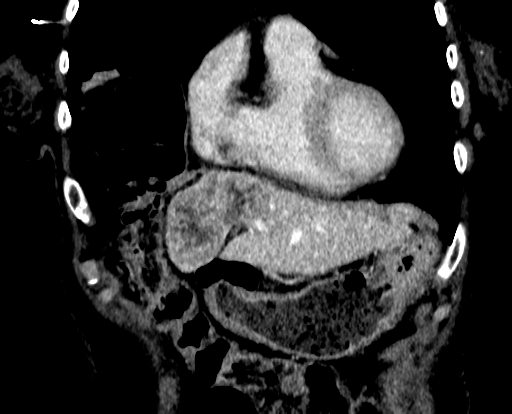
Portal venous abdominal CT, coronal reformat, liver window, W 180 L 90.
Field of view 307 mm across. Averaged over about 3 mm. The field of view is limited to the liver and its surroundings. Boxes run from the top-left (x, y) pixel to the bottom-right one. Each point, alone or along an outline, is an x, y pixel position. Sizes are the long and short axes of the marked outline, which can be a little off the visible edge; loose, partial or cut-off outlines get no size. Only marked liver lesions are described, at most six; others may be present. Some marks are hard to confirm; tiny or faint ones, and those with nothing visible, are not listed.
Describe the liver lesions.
A hypoattenuating mass lesion is seen in the liver; it measures about 68 x 39 mm on this plane.
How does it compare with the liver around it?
It is hypoattenuating to the liver parenchyma by about 20 HU (85 versus 105 HU). It enhances unevenly, from about 50 to 110 HU.
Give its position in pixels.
Its outline runs through 210,173 245,175 260,183 268,193 267,204 259,216 246,222 239,229 228,231 217,249 208,258 194,264 181,263 174,254 171,242 171,230 175,217 174,203 180,195 197,187.